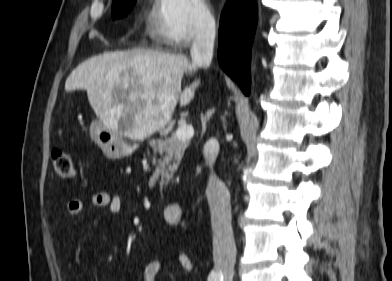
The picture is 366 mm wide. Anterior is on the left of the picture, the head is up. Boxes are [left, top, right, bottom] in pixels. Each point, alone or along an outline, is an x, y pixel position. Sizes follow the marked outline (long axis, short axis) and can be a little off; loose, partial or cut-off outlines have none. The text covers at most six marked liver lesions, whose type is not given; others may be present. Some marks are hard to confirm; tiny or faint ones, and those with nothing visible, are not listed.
Abdominal CT with intravenous contrast, portal venous phase, sagittal reformatted image, soft-tissue window, W 400 L 50.
FINDINGS: There is a large lobulated hypoattenuating lesion in the left lobe. It measures about 90 HU against about 125 HU in the liver around it. It enhances unevenly, from about 45 to 135 HU. Its outline is notched, as when neighboring lesions touch. Position: (136, 99).
Conclusion: Large lobulated hypoattenuating lesion in the left lobe.